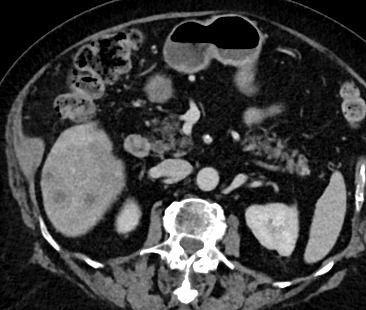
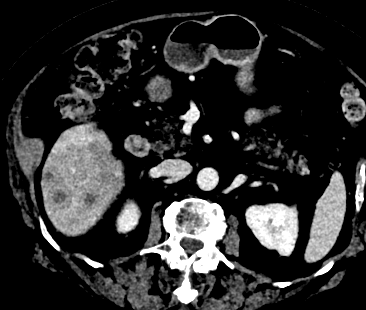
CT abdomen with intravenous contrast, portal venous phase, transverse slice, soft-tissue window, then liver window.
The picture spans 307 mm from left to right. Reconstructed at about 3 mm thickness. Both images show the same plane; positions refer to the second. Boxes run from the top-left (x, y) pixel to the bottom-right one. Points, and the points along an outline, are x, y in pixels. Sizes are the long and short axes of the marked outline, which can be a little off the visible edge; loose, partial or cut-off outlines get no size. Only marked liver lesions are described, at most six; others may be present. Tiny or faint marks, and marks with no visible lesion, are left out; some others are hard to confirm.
Description: At least three marked liver lesions are seen on this slice. (1) Faintly hypoattenuating mass lesion, in the right hepatic lobe, subcapsular, at (100, 149). (2) Lobulated hypoattenuating lesion, in the right liver lobe, at (57, 196). (3) Round poorly enhancing, hypoattenuating focal lesion, 1.4 x 1.2 cm, in the right hepatic lobe, within (83, 193) to (98, 206). Lesion 1 measures about 75 HU against about 90 HU in the liver around it.
Conclusion: Multiple liver lesions in the right lobe. All are hypoattenuating to the liver.